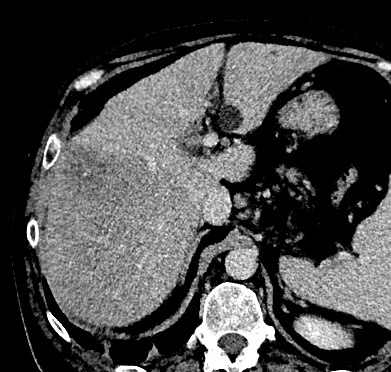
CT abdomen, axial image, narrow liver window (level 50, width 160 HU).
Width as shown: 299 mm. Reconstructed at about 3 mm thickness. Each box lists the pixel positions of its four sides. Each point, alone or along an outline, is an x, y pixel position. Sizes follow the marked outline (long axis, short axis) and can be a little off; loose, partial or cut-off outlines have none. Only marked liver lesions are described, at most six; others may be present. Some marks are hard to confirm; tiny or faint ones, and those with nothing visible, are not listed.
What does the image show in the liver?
This slice shows three marked liver lesions. (1) Large mildly hypoattenuating lesion mostly in the right hepatic lobe, at (106, 180). (2) 20 by 19 mm round hypoattenuating focal lesion in the left liver lobe, within left=218, top=105, right=242, bottom=130. (3) 4 mm hypoattenuating lesion in the left lobe, within left=272, top=51, right=275, bottom=54. At this size, lesion 3 is too small to characterize.
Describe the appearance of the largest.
Lesion 1's attenuation is about 45 HU; the adjacent liver is about 60 HU.